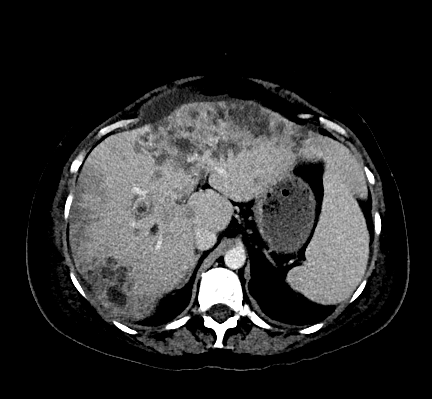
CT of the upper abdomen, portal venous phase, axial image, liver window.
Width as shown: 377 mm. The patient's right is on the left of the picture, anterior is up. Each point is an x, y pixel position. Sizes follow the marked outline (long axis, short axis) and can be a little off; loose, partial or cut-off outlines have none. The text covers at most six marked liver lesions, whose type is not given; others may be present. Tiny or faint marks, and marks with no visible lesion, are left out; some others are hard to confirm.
This slice shows at least eight marked areas, which belong to at least four liver lesions. (1a) Large lobulated hypoattenuating part, in the liver, at (168, 138). (1b) Large lobulated hypoattenuating, poorly enhancing part in the left lobe, at (247, 117). (1c) Ovoid hypoattenuating, poorly enhancing part, 58 x 38 mm, in the right hepatic lobe, toward the back, at (105, 279). (1d) 29 x 17 mm oval poorly enhancing, hypoattenuating part in the left lobe, at (224, 147). (1e) Hypoattenuating part, 19 x 14 mm, in the right lobe, at (141, 210). (2) 9 x 7 mm hypoattenuating focal lesion in the right lobe, at (154, 229). Part 1a's attenuation is about 60 HU; the adjacent liver is about 85 HU. It could be a cluster of lesions or two adjacent lesions that have merged.